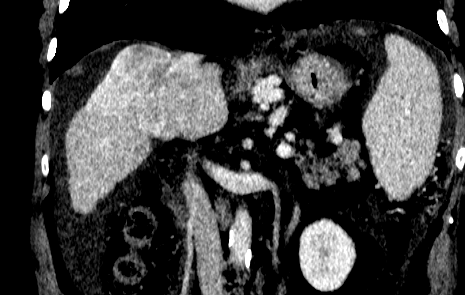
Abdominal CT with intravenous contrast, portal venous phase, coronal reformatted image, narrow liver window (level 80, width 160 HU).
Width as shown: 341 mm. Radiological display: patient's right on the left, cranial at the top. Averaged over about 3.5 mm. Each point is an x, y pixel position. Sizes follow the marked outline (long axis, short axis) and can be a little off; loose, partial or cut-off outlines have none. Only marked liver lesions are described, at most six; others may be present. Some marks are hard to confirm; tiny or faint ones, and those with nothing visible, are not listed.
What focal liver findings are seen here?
This plane shows a hypoattenuating lesion in the liver.
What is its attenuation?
Its attenuation is about 95 HU; the adjacent liver is about 115 HU.
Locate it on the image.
It lies at (146, 62).